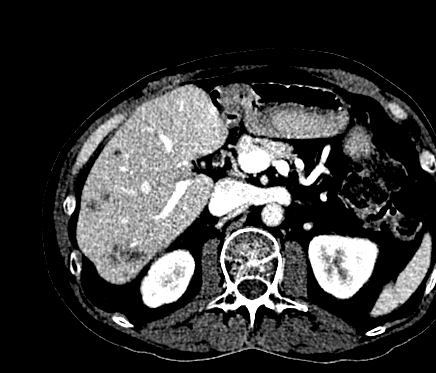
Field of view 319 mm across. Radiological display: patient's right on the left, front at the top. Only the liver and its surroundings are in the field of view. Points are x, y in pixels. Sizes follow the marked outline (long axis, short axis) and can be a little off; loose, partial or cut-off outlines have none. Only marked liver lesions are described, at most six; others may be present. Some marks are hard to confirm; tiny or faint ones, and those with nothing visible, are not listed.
Liver CT with intravenous contrast, portal venous phase, transverse slice, narrow liver window (level 80, width 150 HU).
FINDINGS: This slice shows four marked liver lesions. (1) 25 x 11 mm hypoattenuating focal lesion in the right liver lobe, at (130, 254). (2) 9 mm hypoattenuating focal lesion in the right liver lobe, at (92, 204). (3) Hypoattenuating lesion, 7 mm, in the right liver lobe, at (105, 196). (4) Hypoattenuating lesion, 6 mm, in the right hepatic lobe, at (116, 152). Lesions 2, 3 and 4 are too small to characterize. Lesion 1 is hypoattenuating to the liver parenchyma by about 40 HU (65 versus 105 HU).
Conclusion: Four liver lesions in the right lobe, the largest 2.5 cm on this slice. All are hypoattenuating to the liver.